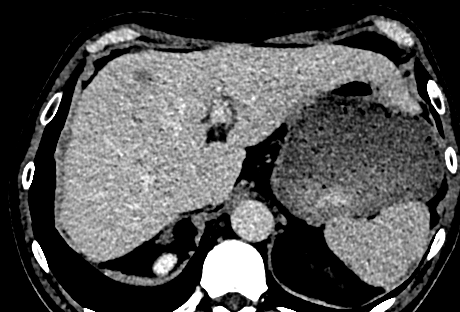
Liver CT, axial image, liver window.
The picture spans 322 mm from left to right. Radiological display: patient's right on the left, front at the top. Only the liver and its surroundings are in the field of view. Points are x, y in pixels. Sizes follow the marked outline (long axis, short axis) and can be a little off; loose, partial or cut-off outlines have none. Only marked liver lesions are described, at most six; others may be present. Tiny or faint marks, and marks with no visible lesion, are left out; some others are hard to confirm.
FINDINGS: A hypoattenuating focal lesion is seen in the liver. It is larger on the slices above. It measures about 70 HU against about 100 HU in the liver around it. It lies at (143, 77).
IMPRESSION: Hypoattenuating focal lesion in the liver on this slice.